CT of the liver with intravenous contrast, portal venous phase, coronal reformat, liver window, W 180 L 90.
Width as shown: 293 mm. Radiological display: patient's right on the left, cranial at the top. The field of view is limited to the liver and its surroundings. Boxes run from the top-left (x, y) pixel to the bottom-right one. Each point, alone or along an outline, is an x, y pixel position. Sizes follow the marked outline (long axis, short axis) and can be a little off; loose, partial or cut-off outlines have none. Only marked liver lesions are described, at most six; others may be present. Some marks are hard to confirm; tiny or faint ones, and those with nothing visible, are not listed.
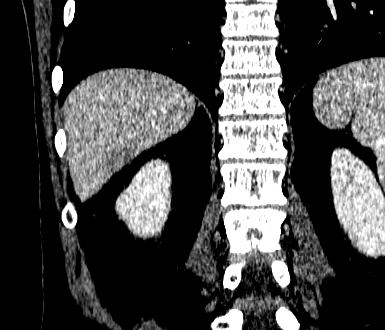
FINDINGS: Ovoid hypoattenuating lesion in the right liver lobe, subcapsular, about 2.4 x 1.6 cm. It measures about 80 HU against about 105 HU in the liver around it. It lies within (106, 145) to (135, 168).
Conclusion: Ovoid hypoattenuating lesion in the right liver lobe, up to 2.4 cm here.